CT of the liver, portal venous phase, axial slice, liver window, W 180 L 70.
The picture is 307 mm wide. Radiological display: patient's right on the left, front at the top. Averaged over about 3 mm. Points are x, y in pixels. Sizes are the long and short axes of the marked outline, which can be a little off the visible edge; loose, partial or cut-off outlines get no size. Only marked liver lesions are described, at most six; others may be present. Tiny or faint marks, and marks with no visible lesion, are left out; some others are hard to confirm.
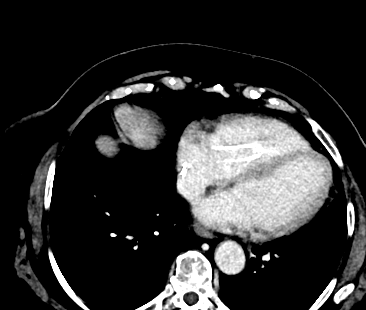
Findings: There is a hypoattenuating lesion in the liver, subcapsular. It is larger on the slices below. It measures about 70 HU against about 90 HU in the liver around it. Location on the image: (137, 112).
IMPRESSION: Hypoattenuating lesion in the liver on this slice.